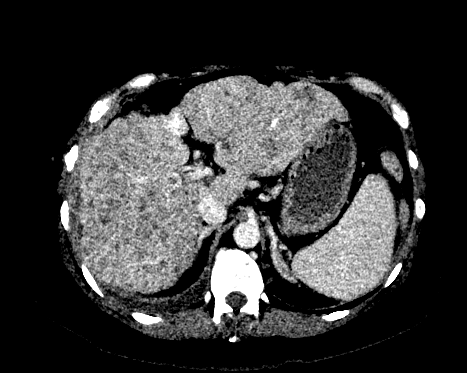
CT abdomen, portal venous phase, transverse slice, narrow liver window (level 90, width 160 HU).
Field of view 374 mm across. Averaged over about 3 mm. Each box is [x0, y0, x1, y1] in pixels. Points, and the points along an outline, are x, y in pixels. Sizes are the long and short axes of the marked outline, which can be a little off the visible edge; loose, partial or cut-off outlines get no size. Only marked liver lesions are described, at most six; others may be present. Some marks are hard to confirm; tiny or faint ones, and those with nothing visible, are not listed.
- Findings: At least two marked liver lesions are seen on this slice. (1) Ovoid hypoattenuating lesion, 1.3 x 1.0 cm, in the left hepatic lobe, outline 269,140 273,141 276,146 275,153 272,155 266,151 264,146 264,144. (2) Hypoattenuating focal lesion in the left lobe, at (300, 92).
- Appearance: Lesion 1 measures about 85 HU against about 110 HU in the liver around it.
- Impression: Multiple liver lesions in the left lobe.